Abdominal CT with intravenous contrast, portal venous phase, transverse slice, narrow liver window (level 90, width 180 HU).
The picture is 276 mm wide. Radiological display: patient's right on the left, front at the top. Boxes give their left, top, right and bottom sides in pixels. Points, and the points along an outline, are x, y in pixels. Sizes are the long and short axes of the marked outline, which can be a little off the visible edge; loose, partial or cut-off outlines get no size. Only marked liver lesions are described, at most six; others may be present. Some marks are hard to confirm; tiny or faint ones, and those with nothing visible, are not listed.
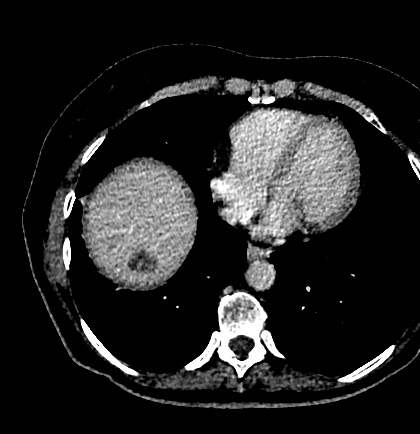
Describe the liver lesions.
A hypoattenuating, poorly enhancing lesion is seen in the right hepatic lobe; it measures about 18 x 14 mm on this slice.
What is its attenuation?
It is hypoattenuating to the liver parenchyma by about 60 HU (45 versus 105 HU). It is well circumscribed.
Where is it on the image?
Its bounding box is left=129, top=251, right=156, bottom=272.